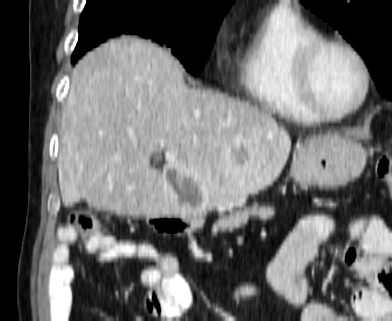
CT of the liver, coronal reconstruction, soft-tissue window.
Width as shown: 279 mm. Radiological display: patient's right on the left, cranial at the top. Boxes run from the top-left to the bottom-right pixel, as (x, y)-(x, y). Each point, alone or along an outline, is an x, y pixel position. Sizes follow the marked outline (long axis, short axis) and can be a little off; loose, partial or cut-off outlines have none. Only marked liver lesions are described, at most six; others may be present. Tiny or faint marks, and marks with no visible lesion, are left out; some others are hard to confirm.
Two marked liver lesions are seen on this plane. (1) Lobulated hypoattenuating lesion, 34 by 19 mm overall, in the liver, outline (168, 169) (176, 169) (179, 177) (193, 177) (193, 180) (197, 181) (197, 185) (199, 186) (201, 194) (201, 202) (199, 203) (199, 206) (180, 206) (177, 194) (175, 193) (173, 186) (169, 185) (169, 181) (167, 180) (166, 173) (168, 172). (2) Hypoattenuating focal lesion in the left liver lobe, at (239, 155). Only its margin lies in this plane. Lesion 1's attenuation is about 55 HU; the adjacent liver is about 135 HU. It is heterogeneous, ranging from about 35 to 95 HU. It may consist of adjoining lesions. It is well defined.